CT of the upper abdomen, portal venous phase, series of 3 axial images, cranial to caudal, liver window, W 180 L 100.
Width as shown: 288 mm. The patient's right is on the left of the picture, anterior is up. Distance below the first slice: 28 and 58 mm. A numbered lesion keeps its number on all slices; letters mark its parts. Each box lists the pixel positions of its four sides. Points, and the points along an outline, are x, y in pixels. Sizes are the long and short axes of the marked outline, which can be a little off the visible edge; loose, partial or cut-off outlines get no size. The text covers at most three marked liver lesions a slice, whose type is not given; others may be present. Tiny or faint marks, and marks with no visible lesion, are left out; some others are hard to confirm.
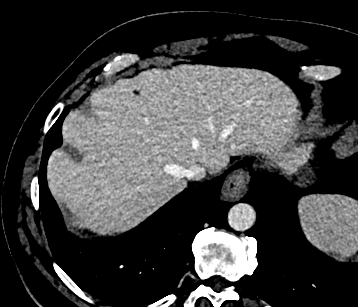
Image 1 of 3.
(1) This slice shows a hypoattenuating focal lesion in the liver, about 0.6 x 0.4 cm. It is too small to characterize. Position: left=133, top=90, right=139, bottom=95.
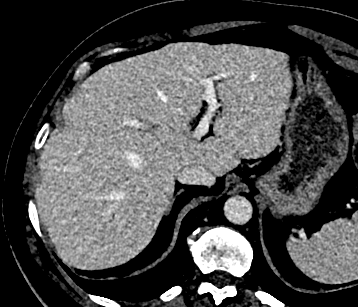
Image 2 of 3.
No liver lesion is outlined on this slice. Liver attenuation is about 115 HU.
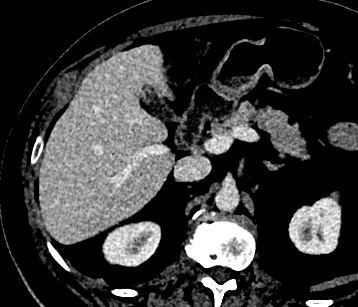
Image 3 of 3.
No marked lesion here. Liver attenuation is about 120 HU.
Summary: The scan holds one marked liver lesion.